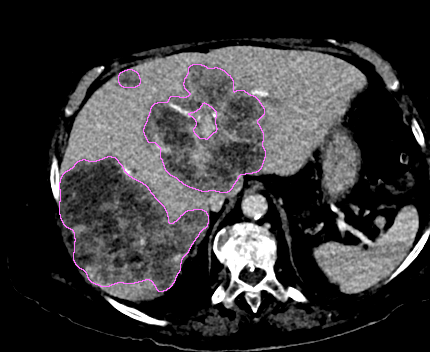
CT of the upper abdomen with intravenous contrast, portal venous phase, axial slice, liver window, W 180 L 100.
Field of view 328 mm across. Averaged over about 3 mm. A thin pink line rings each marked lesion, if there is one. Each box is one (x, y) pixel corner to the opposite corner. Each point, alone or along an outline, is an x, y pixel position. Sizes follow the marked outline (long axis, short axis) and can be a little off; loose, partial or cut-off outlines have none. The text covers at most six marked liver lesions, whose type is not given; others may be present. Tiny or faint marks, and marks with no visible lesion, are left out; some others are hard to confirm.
This slice shows three marked areas, which belong to two liver lesions. (1a) Hypoattenuating part in the right hepatic lobe, 118 x 96 mm overall, at (122, 233). (1b) Hypoattenuating part, 100 x 92 mm overall, in the liver, at (236, 148). (2) Hypoattenuating lesion, 16 x 13 mm, in the right lobe, anteriorly, at (129, 78). Part 1a measures about 60 HU against about 115 HU in the liver around it. It is partially enhancing, ranging from about 35 to 90 HU. It could be a cluster of lesions or two adjacent lesions that have merged.